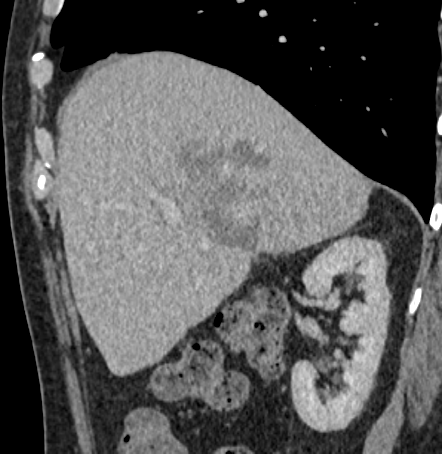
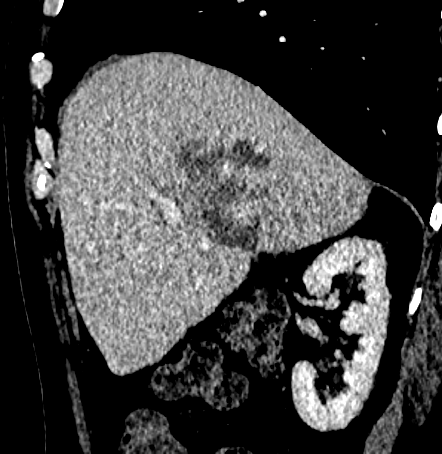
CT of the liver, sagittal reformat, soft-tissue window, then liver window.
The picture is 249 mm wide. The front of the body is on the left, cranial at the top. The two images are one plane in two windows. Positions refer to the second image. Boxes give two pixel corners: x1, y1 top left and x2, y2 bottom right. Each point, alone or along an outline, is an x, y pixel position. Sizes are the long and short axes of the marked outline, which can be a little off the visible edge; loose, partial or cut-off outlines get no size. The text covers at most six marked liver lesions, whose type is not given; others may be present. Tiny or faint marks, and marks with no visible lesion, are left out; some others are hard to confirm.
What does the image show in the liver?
This plane shows a large hypoattenuating lesion mainly in the right lobe.
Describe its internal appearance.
Its attenuation is about 65 HU; the adjacent liver is about 95 HU. Its attenuation is heterogeneous, from about 35 to 105 HU. Its outline is notched, as when neighboring lesions touch.
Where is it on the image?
Position: (219, 189).